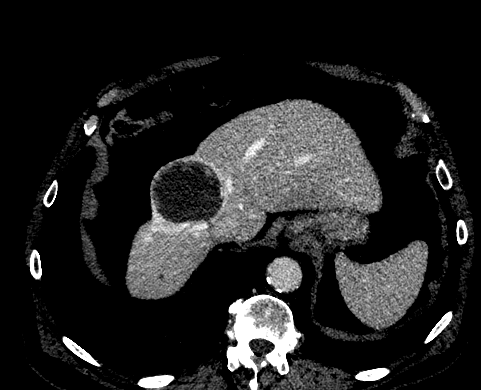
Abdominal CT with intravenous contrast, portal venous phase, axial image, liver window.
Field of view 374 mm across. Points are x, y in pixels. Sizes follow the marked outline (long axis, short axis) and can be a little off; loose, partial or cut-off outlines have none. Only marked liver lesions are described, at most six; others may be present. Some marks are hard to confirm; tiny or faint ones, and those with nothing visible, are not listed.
A hypoattenuating, poorly enhancing lesion is seen in the liver; it measures about 59 x 50 mm on this slice. Its attenuation is about 40 HU; the adjacent liver is about 130 HU.